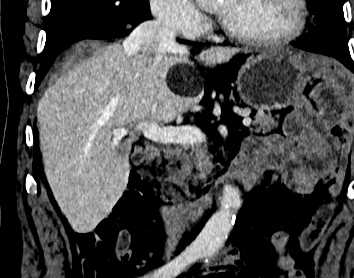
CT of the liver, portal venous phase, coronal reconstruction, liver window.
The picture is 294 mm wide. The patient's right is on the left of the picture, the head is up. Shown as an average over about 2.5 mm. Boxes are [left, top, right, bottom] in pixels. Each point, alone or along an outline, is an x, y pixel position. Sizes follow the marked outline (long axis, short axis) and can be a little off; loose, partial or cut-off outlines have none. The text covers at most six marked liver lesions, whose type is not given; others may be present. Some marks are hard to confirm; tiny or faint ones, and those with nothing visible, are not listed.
Findings: Two marked liver lesions are seen on this plane. (1) Rounded hypoattenuating lesion, 3.2 x 2.8 cm, in the liver, subcapsular, within [167, 63, 201, 97]. (2) Hypoattenuating lesion, in the right liver lobe, at (121, 152). Lesion 1's attenuation is about 15 HU; the adjacent liver is about 100 HU. It is well circumscribed.
Conclusion: Two liver lesions, the largest 3.2 cm on this plane.